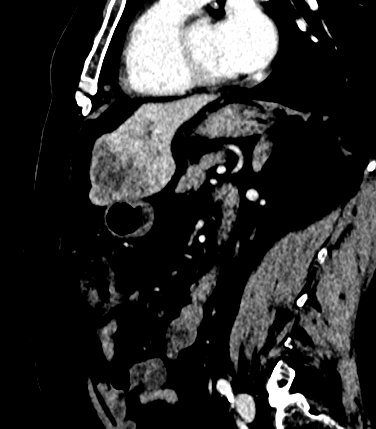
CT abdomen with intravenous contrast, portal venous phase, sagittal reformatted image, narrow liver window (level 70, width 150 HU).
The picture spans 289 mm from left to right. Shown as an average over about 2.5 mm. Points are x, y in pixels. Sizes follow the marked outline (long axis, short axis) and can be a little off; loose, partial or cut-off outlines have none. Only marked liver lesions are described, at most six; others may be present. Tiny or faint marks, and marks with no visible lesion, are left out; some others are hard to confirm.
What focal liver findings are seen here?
Hypoattenuating lesion in the left liver lobe, subcapsular.
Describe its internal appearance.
It is hypoattenuating to the liver parenchyma by about 35 HU (60 versus 95 HU). It is partially enhancing, ranging from about 30 to 95 HU.
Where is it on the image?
Position: (118, 174).